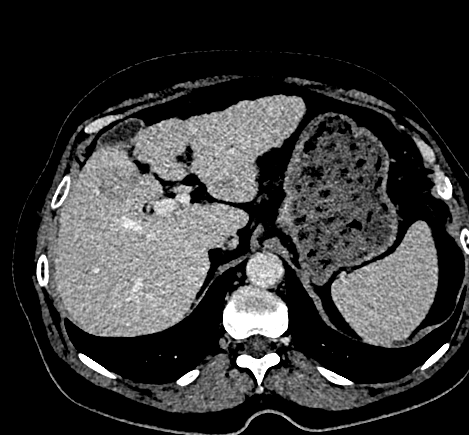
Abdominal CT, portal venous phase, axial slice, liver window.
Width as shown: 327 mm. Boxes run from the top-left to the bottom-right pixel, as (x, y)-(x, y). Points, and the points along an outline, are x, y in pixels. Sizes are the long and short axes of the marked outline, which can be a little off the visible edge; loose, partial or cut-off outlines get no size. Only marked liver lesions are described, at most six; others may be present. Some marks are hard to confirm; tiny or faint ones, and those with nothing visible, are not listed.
This slice shows a round faintly hypoattenuating focal lesion in the right lobe, about 2.9 x 2.7 cm. Its attenuation is about 80 HU; the adjacent liver is about 95 HU. Position: (99, 167)-(137, 204).